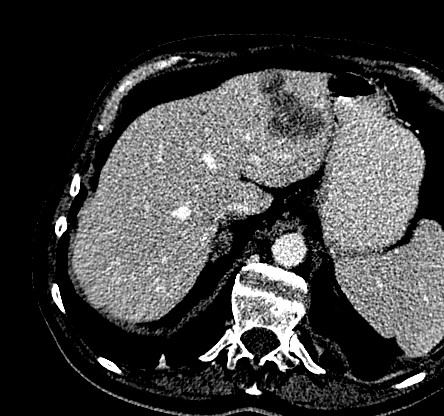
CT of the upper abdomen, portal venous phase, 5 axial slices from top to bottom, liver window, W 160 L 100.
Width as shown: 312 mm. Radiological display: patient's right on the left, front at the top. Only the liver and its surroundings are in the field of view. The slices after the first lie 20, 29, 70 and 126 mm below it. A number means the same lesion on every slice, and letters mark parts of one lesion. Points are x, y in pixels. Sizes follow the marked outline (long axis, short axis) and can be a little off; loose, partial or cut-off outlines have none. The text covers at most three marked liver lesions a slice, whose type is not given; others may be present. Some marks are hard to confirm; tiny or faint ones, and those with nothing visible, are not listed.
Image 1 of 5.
(1) Lobulated hypoattenuating mass lesion in the left lobe, about 58 x 34 mm overall. Its attenuation is about 70 HU; the adjacent liver is about 115 HU. Its outline is notched, as when neighboring lesions touch.
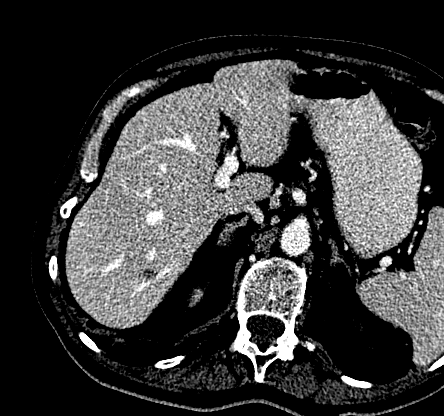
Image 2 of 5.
(2) Hypoattenuating lesion in the right lobe, about 9 x 7 mm. At this size it is too small to characterize. Location on the image: (147, 273).
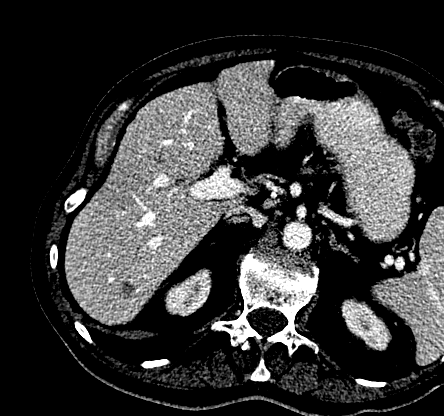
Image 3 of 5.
(3) A rounded hypoattenuating lesion is seen in the right liver lobe; it measures about 11 x 10 mm on this slice. It measures about 70 HU against about 115 HU in the liver around it. Location on the image: (126, 289).
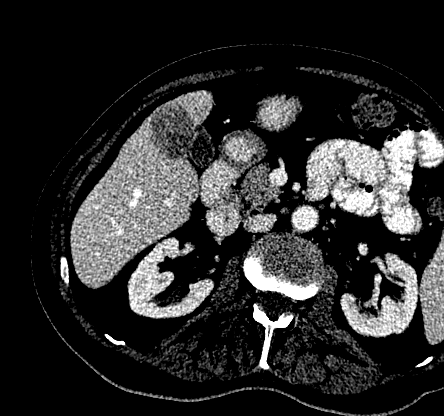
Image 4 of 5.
(4) Hypoattenuating lesion in the liver, about 39 x 30 mm. It is hypoattenuating to the liver parenchyma by about 45 HU (70 versus 115 HU).
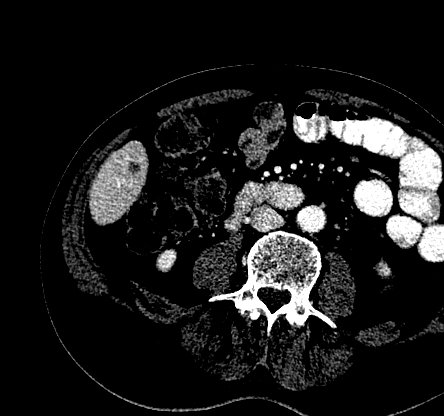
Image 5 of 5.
(5) Hypoattenuating lesion in the right liver lobe, about 8 mm. At this size it is too small to characterize. Position: (134, 167).
Conclusion: These slices show five marked liver lesions in both lobes. The largest spans 50 mm transverse, 54 mm anteroposterior and 48 mm craniocaudal, volume about 39 mL.